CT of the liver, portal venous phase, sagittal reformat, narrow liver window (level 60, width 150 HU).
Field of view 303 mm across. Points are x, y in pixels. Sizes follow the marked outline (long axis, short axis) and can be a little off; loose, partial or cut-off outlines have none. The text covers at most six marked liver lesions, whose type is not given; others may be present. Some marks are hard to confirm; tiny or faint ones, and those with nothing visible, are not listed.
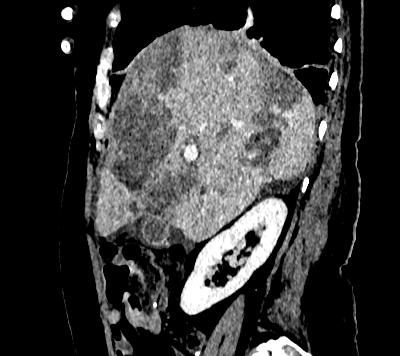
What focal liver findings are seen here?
One marked liver lesion appears as at least six separate parts on this plane. (1a) Poorly enhancing, hypoattenuating part in the liver, 13.9 x 6.3 cm overall, at (142, 127). (1b) Poorly enhancing, hypoattenuating part in the right liver lobe, 8.1 x 3.7 cm overall, at (274, 89). (1c) Hypoattenuating part, in the right liver lobe, at (231, 45). (1d) Round hypoattenuating part, 1.3 x 1.1 cm, in the right liver lobe, at (227, 65). (1e) 1.0 x 0.9 cm round hypoattenuating part in the liver, at (135, 207). (1f) Hypoattenuating part, 1.1 x 0.6 cm, in the right liver lobe, at (225, 129).
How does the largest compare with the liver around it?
Part 1a's attenuation is about 45 HU; the adjacent liver is about 75 HU. It may consist of adjoining lesions.